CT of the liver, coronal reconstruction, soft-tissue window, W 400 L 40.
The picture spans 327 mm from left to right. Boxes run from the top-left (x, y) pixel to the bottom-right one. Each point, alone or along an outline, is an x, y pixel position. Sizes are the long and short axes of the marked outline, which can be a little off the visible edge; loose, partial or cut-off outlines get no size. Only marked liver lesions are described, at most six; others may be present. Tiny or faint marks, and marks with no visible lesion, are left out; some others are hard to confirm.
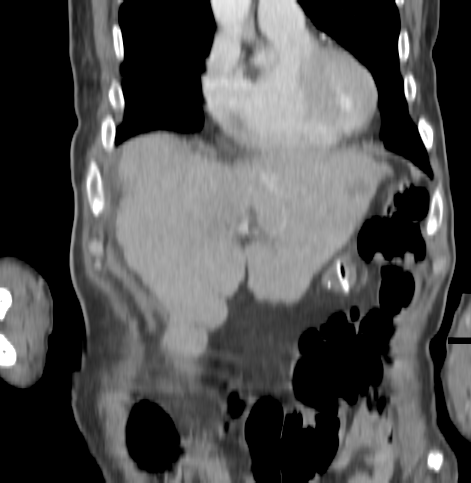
Hypoattenuating focal lesion in the left liver lobe, about 16 by 11 mm. It is hypoattenuating to the liver parenchyma by about 30 HU (60 versus 90 HU). Outline: 353,180 365,180 365,183 368,184 369,187 367,194 354,194 353,197 351,197 350,194 347,194 346,187 348,187 349,184 352,184.